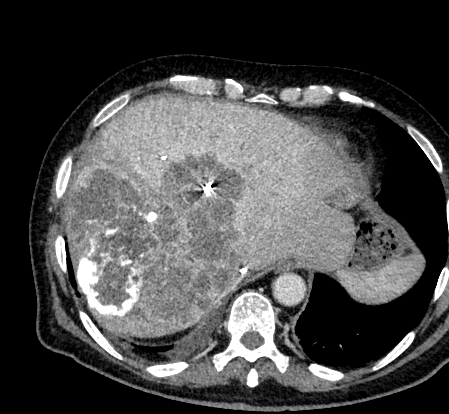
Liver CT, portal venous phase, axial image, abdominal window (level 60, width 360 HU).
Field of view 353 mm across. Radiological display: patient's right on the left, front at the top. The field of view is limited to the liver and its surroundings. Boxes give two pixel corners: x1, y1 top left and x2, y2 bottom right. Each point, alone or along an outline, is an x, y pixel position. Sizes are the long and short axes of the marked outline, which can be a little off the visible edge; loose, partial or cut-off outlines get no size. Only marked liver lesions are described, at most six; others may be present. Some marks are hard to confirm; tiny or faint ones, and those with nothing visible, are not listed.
FINDINGS: Two marked liver lesions are seen on this slice. (1) 158 by 140 mm heterogeneous mass lesion in the liver, within x1=69 y1=155 x2=243 y2=332. (2) Hypoattenuating lesion, 20 by 16 mm, in the left liver lobe, within x1=326 y1=188 x2=350 y2=207. Lesion 1 is heterogeneous, ranging from about 30 to 235 HU. A markedly hyperattenuating focus of over 500 HU lies within it at (86, 267).
Impression: Two liver lesions in both lobes, the largest 15.8 cm on this slice.